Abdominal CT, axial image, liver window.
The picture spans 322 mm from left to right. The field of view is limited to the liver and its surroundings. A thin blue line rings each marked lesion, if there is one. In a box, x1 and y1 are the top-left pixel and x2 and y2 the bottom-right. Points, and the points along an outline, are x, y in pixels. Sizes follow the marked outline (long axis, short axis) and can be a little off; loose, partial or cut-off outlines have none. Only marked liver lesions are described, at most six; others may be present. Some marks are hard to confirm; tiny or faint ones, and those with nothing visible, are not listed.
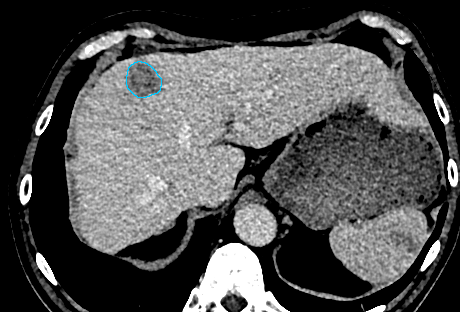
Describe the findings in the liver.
A rounded hypoattenuating lesion is seen in the liver; it measures about 2.6 x 2.2 cm on this slice.
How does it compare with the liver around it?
It is hypoattenuating to the liver parenchyma by about 40 HU (65 versus 105 HU).